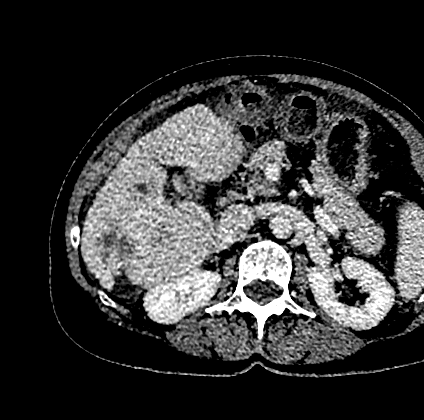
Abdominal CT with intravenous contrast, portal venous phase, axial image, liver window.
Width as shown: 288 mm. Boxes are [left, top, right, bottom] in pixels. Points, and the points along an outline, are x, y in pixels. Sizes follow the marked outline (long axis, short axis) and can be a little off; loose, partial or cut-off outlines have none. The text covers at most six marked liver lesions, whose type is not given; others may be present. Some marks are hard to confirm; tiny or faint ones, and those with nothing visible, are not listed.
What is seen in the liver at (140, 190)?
Hypoattenuating, poorly enhancing lesion in the right liver lobe. This slice passes near its lower end. It measures about 50 HU against about 95 HU in the liver around it.
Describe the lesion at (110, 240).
Poorly enhancing, hypoattenuating lesion in the right hepatic lobe. It is hypoattenuating to the liver parenchyma by about 45 HU (50 versus 95 HU).